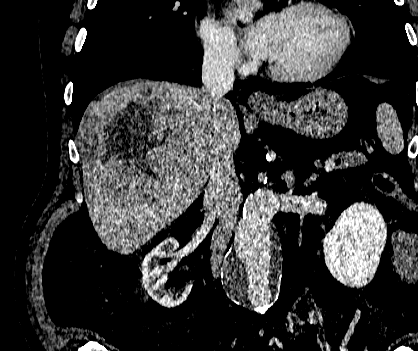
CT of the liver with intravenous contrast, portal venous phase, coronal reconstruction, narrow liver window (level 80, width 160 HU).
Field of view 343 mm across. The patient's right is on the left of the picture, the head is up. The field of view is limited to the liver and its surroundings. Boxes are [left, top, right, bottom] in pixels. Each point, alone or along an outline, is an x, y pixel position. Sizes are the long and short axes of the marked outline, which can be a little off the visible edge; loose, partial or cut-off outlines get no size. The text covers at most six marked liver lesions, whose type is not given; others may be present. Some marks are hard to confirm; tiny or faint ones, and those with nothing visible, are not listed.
Large hypoattenuating lesion mostly in the right hepatic lobe. It measures about 65 HU against about 85 HU in the liver around it. It is partially enhancing, ranging from about 10 to 95 HU. Position: (136, 146).